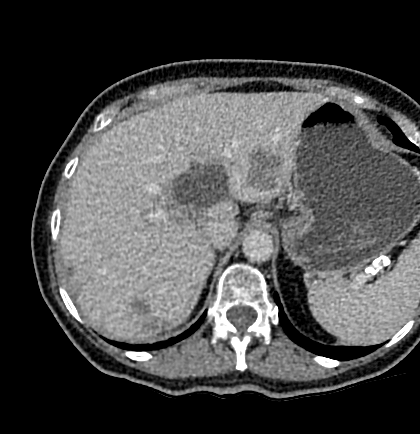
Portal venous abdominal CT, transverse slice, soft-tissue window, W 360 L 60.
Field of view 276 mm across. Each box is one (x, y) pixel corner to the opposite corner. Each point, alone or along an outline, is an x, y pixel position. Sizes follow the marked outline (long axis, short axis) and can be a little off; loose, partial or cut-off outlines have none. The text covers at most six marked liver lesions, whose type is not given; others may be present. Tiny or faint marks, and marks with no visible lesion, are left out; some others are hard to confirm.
Description: Four marked liver lesions are seen on this slice. (1) Hypoattenuating lesion, 4.8 x 3.3 cm, in the liver, outline 194,161 201,164 220,165 223,167 228,177 229,195 226,199 215,204 209,210 209,219 204,229 201,231 179,225 176,222 173,212 169,206 172,181 176,176 184,172. (2) Rounded poorly enhancing, hypoattenuating focal lesion, 2.9 x 2.5 cm, mostly in the left hepatic lobe, outline 257,148 270,150 281,156 283,159 280,179 277,185 269,190 261,190 247,182 249,155. (3) Poorly enhancing, hypoattenuating focal lesion, 1.4 x 1.1 cm, in the right liver lobe, toward the back, outline 135,298 142,298 146,300 149,305 148,313 142,315 132,310 130,304. (4) Poorly enhancing, hypoattenuating lesion in the right lobe, toward the back, at (152, 327). Lesion 1 is hypoattenuating to the liver parenchyma by about 75 HU (25 versus 100 HU). It enhances only in part, measuring from about -5 to 85 HU. Its margin is well defined.
Conclusion: Multiple liver lesions in both lobes, up to 4.8 cm here. All are hypoattenuating to the liver.